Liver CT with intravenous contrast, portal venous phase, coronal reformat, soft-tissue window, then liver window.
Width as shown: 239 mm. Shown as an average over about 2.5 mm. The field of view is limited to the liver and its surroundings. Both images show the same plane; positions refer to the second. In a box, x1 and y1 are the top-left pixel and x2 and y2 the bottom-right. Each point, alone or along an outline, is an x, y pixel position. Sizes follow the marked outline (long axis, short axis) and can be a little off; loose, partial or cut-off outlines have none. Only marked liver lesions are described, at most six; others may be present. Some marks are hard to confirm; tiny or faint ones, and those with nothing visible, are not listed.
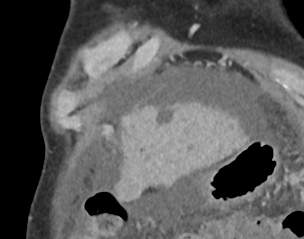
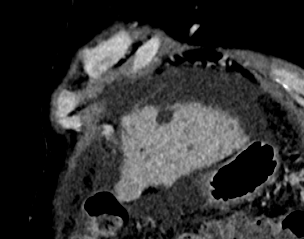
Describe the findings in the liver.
This plane shows an oval hypoattenuating focal lesion in the left hepatic lobe, about 1.6 x 1.2 cm.
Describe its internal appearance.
Its attenuation is about 25 HU; the adjacent liver is about 90 HU. It is well circumscribed.
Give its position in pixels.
Its edge follows 164,107 170,108 172,110 172,117 168,123 158,124 156,121 157,113 161,108.